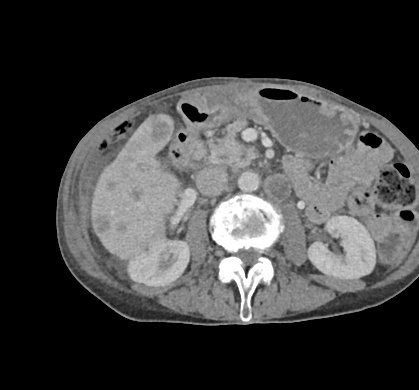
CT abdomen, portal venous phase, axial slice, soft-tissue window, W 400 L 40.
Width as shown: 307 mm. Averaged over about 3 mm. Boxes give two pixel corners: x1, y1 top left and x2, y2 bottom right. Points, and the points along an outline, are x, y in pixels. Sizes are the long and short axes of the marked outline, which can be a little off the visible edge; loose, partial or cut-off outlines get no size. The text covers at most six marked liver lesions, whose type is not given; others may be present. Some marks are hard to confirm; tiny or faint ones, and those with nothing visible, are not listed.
On this image: Five focal liver lesions are marked on this slice. (1) Rounded hypoattenuating, poorly enhancing lesion in the liver, at (160, 129). This slice passes near its lower end. (2) Rounded hypoattenuating, poorly enhancing lesion, in the right lobe, at (102, 224). This slice passes near its lower end. (3) 8 mm hypoattenuating lesion in the right liver lobe, within x1=131 y1=189 x2=141 y2=199. (4) Hypoattenuating lesion, 7 mm, in the right liver lobe, within x1=117 y1=223 x2=125 y2=231. (5) Hypoattenuating lesion in the right lobe, at (111, 185). It is larger on the slices below. Lesion 1 measures about 60 HU against about 100 HU in the liver around it.
Impression: Five liver lesions on this slice. All are hypoattenuating to the liver.